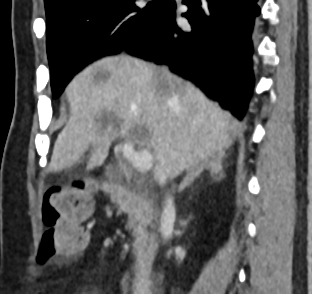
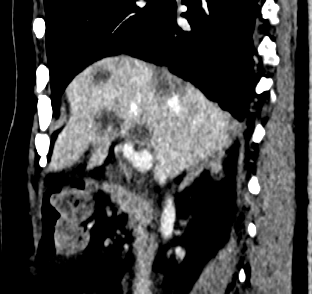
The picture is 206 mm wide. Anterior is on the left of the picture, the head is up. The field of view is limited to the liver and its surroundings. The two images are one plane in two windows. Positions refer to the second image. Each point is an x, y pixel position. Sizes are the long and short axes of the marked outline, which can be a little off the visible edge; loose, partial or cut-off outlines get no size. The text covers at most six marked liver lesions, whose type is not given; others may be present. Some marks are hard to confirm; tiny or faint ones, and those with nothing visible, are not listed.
Abdominal CT, portal venous phase, sagittal reformat, soft-tissue window, then liver window.
- Findings: This plane shows at least five marked liver lesions. (1) 2.5 x 2.0 cm poorly enhancing, hypoattenuating focal lesion in the liver, at (166, 84). (2) Hypoattenuating, poorly enhancing lesion, 2.1 x 1.9 cm, in the liver, at (107, 122). (3) Poorly enhancing, hypoattenuating focal lesion, 1.5 x 1.3 cm, in the liver, at (139, 132). (4) 1.3 x 0.9 cm oval hypoattenuating lesion in the liver, at (99, 76). (5) Poorly enhancing, hypoattenuating lesion, in the liver, abutting the liver capsule, at (233, 133). Only its margin lies in this plane.
- Appearance: Lesion 1 is hypoattenuating to the liver parenchyma by about 45 HU (60 versus 105 HU).
- Impression: Multiple liver lesions, up to 2.5 cm here. All are hypoattenuating to the liver.